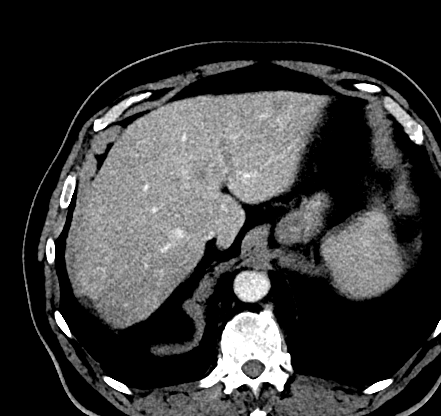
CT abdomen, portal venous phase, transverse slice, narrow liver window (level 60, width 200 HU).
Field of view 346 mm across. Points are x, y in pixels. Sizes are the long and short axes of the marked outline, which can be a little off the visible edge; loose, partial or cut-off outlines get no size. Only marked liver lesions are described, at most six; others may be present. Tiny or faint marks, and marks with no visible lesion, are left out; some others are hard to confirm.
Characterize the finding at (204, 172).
Lobulated slightly hypoattenuating lesion mostly in the left hepatic lobe. Its attenuation is about 75 HU; the adjacent liver is about 90 HU. Its outline is notched, as when neighboring lesions touch.
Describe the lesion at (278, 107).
Ovoid hypoattenuating focal lesion in the left hepatic lobe. This slice passes near its upper end. Its attenuation is about 65 HU; the adjacent liver is about 85 HU.